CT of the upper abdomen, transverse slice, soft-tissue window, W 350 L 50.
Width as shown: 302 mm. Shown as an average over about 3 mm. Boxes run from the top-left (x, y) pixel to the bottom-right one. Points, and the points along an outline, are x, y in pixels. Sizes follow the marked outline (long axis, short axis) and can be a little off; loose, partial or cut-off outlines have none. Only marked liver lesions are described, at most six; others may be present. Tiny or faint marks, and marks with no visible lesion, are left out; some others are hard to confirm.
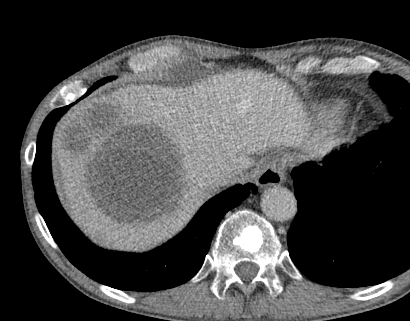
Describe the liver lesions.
There is a hypoattenuating mass lesion mainly in the right lobe, measuring about 10.2 x 7.4 cm.
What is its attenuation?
It measures about 30 HU against about 85 HU in the liver around it.
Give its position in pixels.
It lies within (62, 102) to (184, 223).